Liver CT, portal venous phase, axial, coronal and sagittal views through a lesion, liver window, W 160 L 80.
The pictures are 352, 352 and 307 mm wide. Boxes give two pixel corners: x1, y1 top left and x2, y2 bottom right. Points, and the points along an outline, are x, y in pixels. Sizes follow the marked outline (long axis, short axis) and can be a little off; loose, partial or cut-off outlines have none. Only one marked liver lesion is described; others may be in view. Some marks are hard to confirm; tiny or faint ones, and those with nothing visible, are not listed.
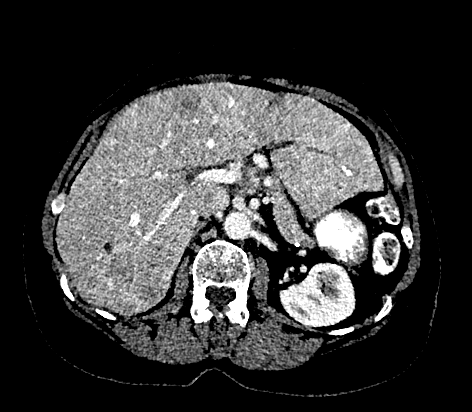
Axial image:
This slice shows a rounded mildly hypoattenuating focal lesion in the left lobe, about 2.6 x 2.4 cm. It measures about 85 HU against about 100 HU in the liver around it. Its edge follows 180,88 192,88 199,94 201,98 202,110 198,115 191,118 180,117 172,109 170,102 171,96 176,90.
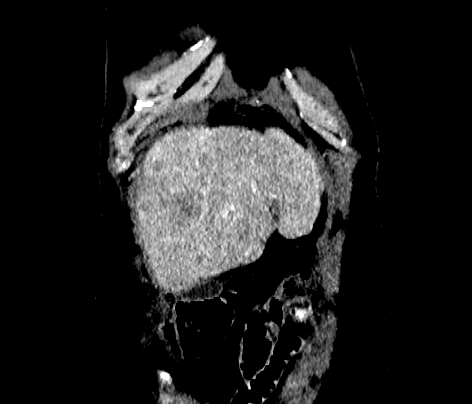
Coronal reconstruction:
3.0 x 2.5 cm. Its outline runs through 192,189 196,189 202,195 201,212 198,218 192,220 189,224 176,224 171,218 170,201 177,193 191,191.
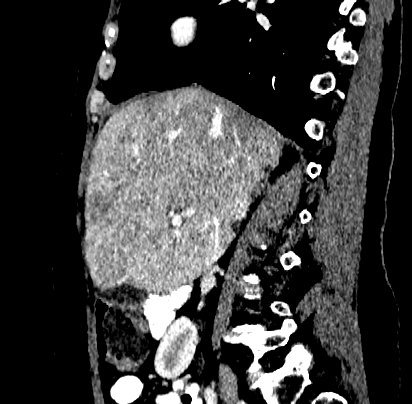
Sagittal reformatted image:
It lies at (103, 208).
Summary: Rounded mildly hypoattenuating focal lesion in the left lobe.